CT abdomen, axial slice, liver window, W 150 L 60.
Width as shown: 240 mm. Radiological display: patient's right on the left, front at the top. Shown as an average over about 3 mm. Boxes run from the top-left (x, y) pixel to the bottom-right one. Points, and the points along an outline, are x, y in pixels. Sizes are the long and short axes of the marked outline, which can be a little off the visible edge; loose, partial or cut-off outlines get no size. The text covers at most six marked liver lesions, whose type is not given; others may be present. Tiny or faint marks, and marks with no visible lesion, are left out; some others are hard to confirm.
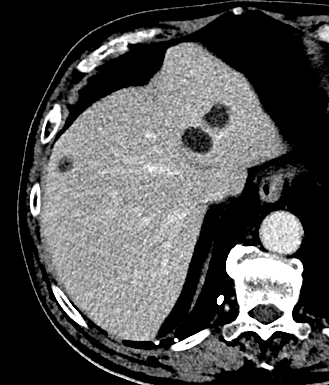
Description: This slice shows three marked liver lesions. (1) 23 x 17 mm oval hypoattenuating focal lesion in the liver, outline 188,128 198,128 208,134 211,139 211,147 209,150 206,152 198,152 193,151 184,145 182,141 182,135. (2) Round hypoattenuating focal lesion, 21 x 18 mm, mainly in the left lobe, outline 216,104 222,104 229,109 228,122 222,128 212,128 208,126 204,121 204,115. (3) Round hypoattenuating lesion, 12 x 10 mm, in the right hepatic lobe, outline 65,157 71,161 72,165 68,170 60,171 57,167 58,162. Lesion 1 measures about 5 HU against about 80 HU in the liver around it. Its margin is well defined.
IMPRESSION: Multiple liver lesions in both lobes, up to 2.3 cm here. All are hypoattenuating to the liver.